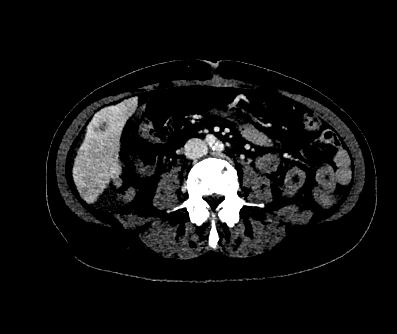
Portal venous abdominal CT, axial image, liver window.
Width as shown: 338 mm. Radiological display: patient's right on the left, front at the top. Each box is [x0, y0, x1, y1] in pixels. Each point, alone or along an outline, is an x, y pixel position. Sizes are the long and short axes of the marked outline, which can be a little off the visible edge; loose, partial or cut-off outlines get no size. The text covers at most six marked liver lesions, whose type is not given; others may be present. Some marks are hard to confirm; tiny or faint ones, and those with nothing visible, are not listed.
Description: This slice shows a faintly hyperattenuating lesion in the right hepatic lobe, anteriorly. Its attenuation is about 115 HU; the adjacent liver is about 100 HU. Location on the image: (107, 124).
Conclusion: Faintly hyperattenuating lesion in the right hepatic lobe on this slice.